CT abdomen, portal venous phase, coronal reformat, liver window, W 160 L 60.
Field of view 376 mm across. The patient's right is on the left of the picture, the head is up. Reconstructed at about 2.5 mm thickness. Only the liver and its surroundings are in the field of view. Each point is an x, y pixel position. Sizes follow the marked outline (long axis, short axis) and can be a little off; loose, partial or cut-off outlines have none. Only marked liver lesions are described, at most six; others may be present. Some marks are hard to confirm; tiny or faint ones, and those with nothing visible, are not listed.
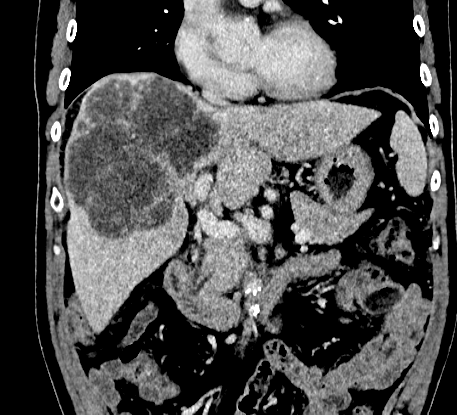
Findings: There is a large hypoattenuating, poorly enhancing mass mainly in the right lobe. It measures about 35 HU against about 85 HU in the liver around it. It lies at (119, 169).
IMPRESSION: Large hypoattenuating, poorly enhancing mass mainly in the right lobe on this plane.